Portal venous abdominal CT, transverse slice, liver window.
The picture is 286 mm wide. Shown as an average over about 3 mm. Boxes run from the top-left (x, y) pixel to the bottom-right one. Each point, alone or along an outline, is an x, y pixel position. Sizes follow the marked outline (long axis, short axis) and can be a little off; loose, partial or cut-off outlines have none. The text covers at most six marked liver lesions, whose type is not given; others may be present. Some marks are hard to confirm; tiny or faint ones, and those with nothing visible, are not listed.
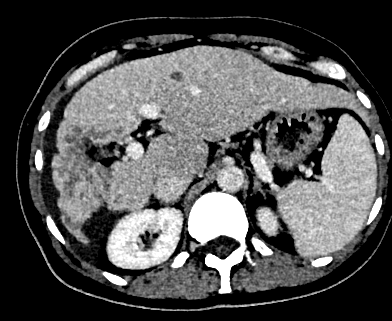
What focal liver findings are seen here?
Three focal liver lesions are marked on this slice. (1) Hypoattenuating mass lesion in the right hepatic lobe, at (76, 163). (2) Hypoattenuating lesion, in the right lobe, toward the back, at (67, 218). (3) Hypoattenuating lesion, 8 mm, in the liver, outline 173,72 179,72 181,74 181,79 176,80 172,78 171,74. At this size, lesion 3 is too small to characterize.
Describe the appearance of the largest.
Lesion 1 is hypoattenuating to the liver parenchyma by about 25 HU (75 versus 100 HU). Its outline is notched, as when neighboring lesions touch.